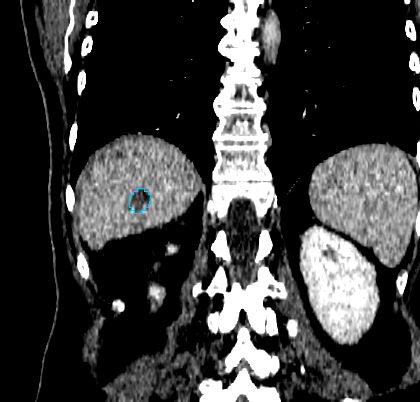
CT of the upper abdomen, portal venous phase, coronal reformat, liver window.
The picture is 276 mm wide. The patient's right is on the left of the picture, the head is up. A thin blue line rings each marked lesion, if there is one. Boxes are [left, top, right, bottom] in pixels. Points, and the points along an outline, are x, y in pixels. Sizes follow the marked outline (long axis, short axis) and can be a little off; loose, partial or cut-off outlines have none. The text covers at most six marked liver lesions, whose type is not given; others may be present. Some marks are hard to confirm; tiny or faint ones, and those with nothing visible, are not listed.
This plane shows a hypoattenuating, poorly enhancing lesion in the right liver lobe, about 16 by 12 mm. It is hypoattenuating to the liver parenchyma by about 55 HU (50 versus 105 HU). Its margin is well defined.